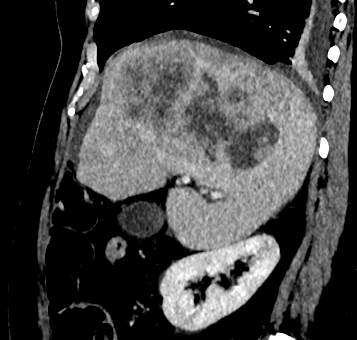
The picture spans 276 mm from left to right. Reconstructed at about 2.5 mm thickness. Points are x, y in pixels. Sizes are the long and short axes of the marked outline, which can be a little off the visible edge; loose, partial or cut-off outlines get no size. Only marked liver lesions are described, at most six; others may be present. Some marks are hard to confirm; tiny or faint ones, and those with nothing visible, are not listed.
Abdominal CT, sagittal reformat, liver window, W 180 L 70.
On this image: There is a lobulated hypoattenuating lesion in the liver, measuring about 133 x 70 mm overall. It measures about 55 HU against about 90 HU in the liver around it. Its attenuation is heterogeneous, from about 25 to 85 HU. It could be a cluster of lesions or two adjacent lesions that have merged.
IMPRESSION: Lobulated hypoattenuating lesion, 13.3 cm, in the liver.